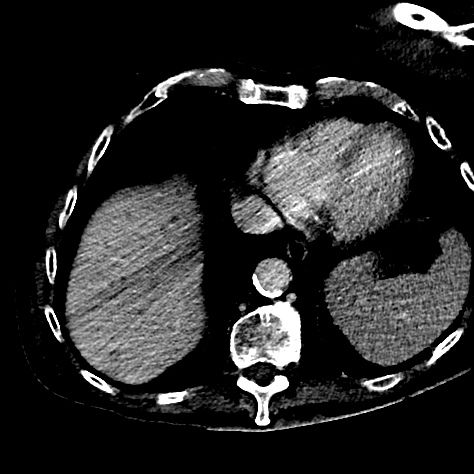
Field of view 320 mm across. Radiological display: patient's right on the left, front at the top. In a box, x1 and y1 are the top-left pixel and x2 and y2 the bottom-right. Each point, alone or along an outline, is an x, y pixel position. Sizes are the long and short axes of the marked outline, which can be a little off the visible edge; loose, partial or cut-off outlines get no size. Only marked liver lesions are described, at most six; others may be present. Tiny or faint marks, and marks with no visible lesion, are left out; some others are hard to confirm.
CT abdomen with intravenous contrast, portal venous phase, axial image, liver window, W 160 L 110.
Findings: This slice shows two marked liver lesions. (1) Hypoattenuating lesion in the right liver lobe, posteriorly, at (113, 353). This slice passes near its upper end. (2) Hypoattenuating lesion, 0.5 cm, in the liver, within x1=171 y1=216 x2=177 y2=221. At this size, lesion 2 is too small to characterize.
IMPRESSION: Multiple liver lesions.